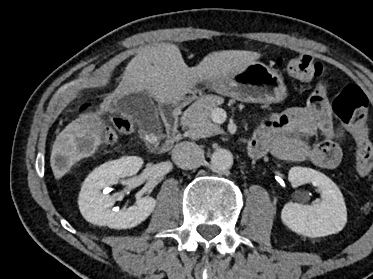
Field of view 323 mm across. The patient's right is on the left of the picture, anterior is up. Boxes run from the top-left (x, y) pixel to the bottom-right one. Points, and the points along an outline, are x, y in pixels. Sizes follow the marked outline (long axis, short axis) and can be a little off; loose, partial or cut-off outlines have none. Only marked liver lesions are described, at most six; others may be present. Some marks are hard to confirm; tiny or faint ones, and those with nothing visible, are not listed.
Liver CT, axial image, abdominal window (level 60, width 360 HU).
On this image: At least two marked liver lesions are seen on this slice. (1) Oval hypoattenuating mass in the right lobe, abutting the liver capsule, at (88, 128). It is larger on the slices above. (2) Rounded hypoattenuating lesion, 14 x 13 mm, in the right hepatic lobe, outline 57,155 65,156 68,159 68,165 65,168 58,169 55,166 54,158. Lesion 1 measures about 60 HU against about 85 HU in the liver around it.
Impression: Multiple liver lesions in the right lobe.